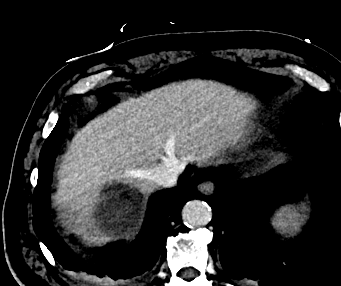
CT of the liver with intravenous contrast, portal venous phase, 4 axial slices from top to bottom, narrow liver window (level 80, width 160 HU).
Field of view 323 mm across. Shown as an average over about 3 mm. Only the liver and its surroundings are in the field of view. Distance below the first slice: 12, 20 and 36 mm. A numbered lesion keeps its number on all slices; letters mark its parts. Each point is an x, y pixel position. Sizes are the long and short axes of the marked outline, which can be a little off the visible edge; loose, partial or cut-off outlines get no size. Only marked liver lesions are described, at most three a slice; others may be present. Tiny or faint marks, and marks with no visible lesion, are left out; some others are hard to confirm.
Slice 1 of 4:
(1) This slice shows a hypoattenuating lesion in the right hepatic lobe, toward the back, subcapsular, about 57 x 55 mm. It measures about 30 HU against about 90 HU in the liver around it.
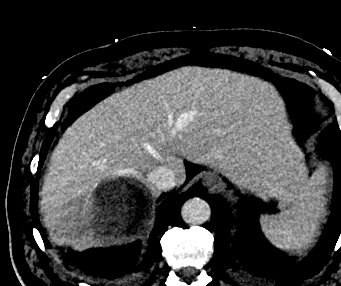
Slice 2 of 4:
(1) This slice shows a round hypoattenuating mass lesion mainly in the right lobe, subcapsular, about 70 x 65 mm. It measures about 25 HU against about 85 HU in the liver around it.
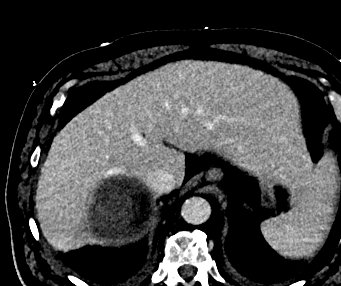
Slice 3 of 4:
(1) A round hypoattenuating lesion is seen mainly in the right lobe; it measures about 75 x 66 mm on this slice. It measures about 30 HU against about 90 HU in the liver around it.
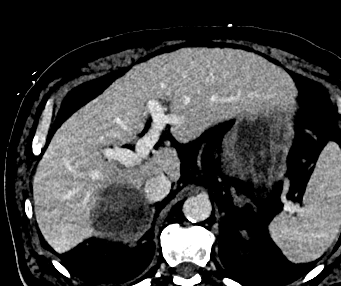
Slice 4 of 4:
(1) There is a round hypoattenuating, poorly enhancing mass lesion in the right liver lobe, posteriorly, measuring about 59 x 55 mm. It measures about 35 HU against about 90 HU in the liver around it.
Summary: These slices show one marked liver lesion in the right lobe. It spans 68 mm transverse, 66 mm anteroposterior and 64 mm craniocaudal, volume about 150 mL.